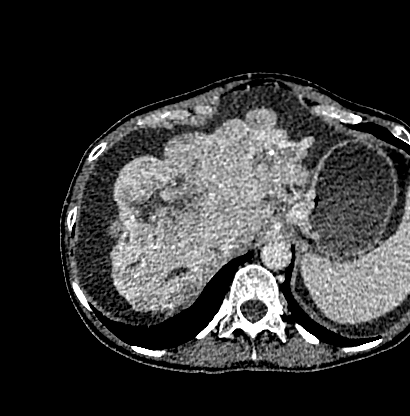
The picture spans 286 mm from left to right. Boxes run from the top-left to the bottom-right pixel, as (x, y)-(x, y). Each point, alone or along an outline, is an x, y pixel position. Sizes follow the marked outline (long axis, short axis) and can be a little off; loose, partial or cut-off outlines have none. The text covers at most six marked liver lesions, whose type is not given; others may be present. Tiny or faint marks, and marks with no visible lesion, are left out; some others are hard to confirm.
Abdominal CT, portal venous phase, axial slice, narrow liver window (level 80, width 200 HU).
On this image: A large hypoattenuating lesion is seen mainly in the right lobe. It is hypoattenuating to the liver parenchyma by about 20 HU (90 versus 110 HU). It is partially enhancing, ranging from about 35 to 130 HU. Position: (158, 200).
IMPRESSION: Large hypoattenuating lesion mainly in the right lobe on this slice.